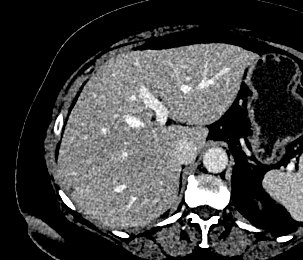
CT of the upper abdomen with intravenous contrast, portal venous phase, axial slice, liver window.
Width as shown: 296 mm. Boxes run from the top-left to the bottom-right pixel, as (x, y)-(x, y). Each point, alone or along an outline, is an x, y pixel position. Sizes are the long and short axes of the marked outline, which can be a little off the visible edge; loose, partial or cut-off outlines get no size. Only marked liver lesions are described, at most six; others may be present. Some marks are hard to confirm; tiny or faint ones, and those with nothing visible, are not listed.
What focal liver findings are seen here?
There is a hypoattenuating focal lesion in the right liver lobe, toward the back, measuring about 0.8 x 0.6 cm. At this size it is too small to characterize.
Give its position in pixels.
Its outline runs through (67, 188) (73, 188) (74, 190) (73, 192) (69, 193) (67, 192).